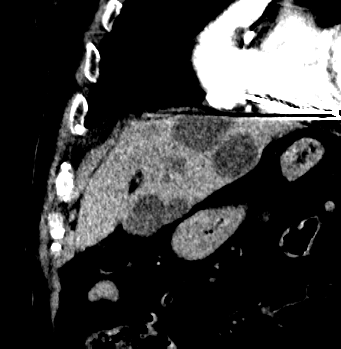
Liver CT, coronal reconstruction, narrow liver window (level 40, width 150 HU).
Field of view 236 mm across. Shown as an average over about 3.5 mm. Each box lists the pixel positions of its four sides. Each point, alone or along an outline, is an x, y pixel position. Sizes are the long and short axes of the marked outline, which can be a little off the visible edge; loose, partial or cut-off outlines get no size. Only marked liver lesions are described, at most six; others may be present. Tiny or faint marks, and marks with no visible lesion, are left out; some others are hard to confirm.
This plane shows three marked areas that join into one lesion outside it. (1a) Lobulated hypoattenuating part, 62 by 33 mm overall, in the liver, within left=175, top=116, right=257, bottom=177. (1b) Lobulated hypoattenuating part in the liver, 43 by 27 mm overall, within left=127, top=195, right=186, bottom=235. (1c) 13 by 12 mm hypoattenuating part in the liver, within left=166, top=158, right=183, bottom=173. Part 1a's attenuation is about 5 HU; the adjacent liver is about 50 HU. Its outline is notched, as when neighboring lesions touch.